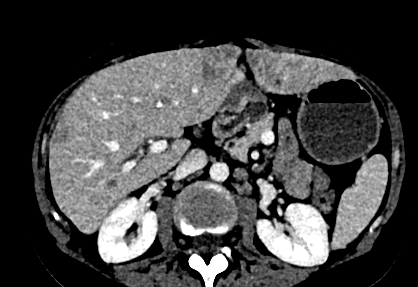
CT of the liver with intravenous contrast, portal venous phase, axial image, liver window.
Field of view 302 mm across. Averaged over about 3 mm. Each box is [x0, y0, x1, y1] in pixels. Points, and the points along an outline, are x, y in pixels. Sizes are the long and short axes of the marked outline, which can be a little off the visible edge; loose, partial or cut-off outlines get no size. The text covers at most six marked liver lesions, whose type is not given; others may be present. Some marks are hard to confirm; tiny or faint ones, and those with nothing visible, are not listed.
FINDINGS: At least three marked liver lesions are seen on this slice. (1) 3.2 x 1.9 cm hypoattenuating mass in the left lobe, subcapsular, outline 225,45 232,46 236,50 236,55 225,72 219,78 208,82 202,76 202,62 205,55 208,50. (2) Hypoattenuating lesion, in the right lobe, at (60, 135). It is larger on the slices below. (3) Hypoattenuating lesion, 0.7 cm, in the right hepatic lobe, outline 112,179 115,180 116,184 110,187 107,185 107,182. Lesion 3 is too small to characterize. Lesion 1 is hypoattenuating to the liver parenchyma by about 20 HU (80 versus 100 HU).
Impression: Multiple liver lesions in both lobes, up to 3.2 cm here. All are hypoattenuating to the liver.